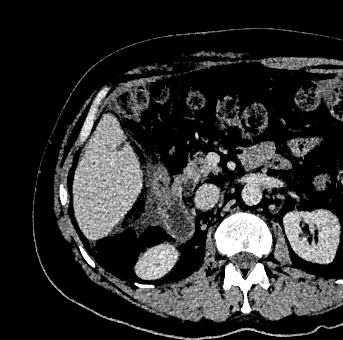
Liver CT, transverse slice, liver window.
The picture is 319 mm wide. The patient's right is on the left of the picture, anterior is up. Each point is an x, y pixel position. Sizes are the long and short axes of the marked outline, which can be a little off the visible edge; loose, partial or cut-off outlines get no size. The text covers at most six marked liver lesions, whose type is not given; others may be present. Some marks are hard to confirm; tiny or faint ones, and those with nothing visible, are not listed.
FINDINGS: Hypoattenuating focal lesion in the right lobe, about 9 x 6 mm. It is too small to characterize. It lies at (122, 145).
Conclusion: Hypoattenuating focal lesion in the right lobe, 9 mm on this slice.